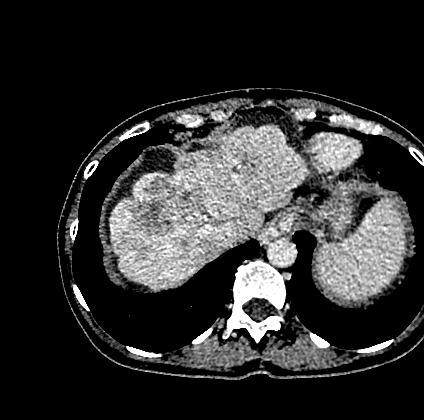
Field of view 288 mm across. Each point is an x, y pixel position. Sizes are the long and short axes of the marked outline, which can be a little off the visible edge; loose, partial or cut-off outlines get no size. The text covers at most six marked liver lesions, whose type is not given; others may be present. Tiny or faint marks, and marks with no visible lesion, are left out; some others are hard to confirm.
Liver CT, portal venous phase, axial slice, liver window, W 150 L 70.
{"findings": "There is a hypoattenuating mass lesion mainly in the right lobe.", "appearance": "It measures about 80 HU against about 100 HU in the liver around it. It shows heterogeneous contrast enhancement, from about 50 to 110 HU.", "position": "(168, 200).", "impression": "Hypoattenuating mass lesion mainly in the right lobe."}